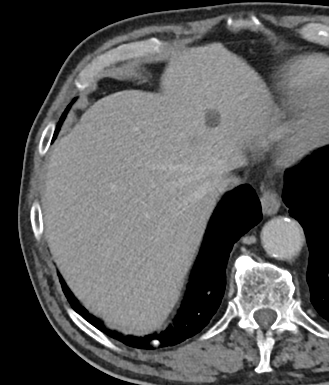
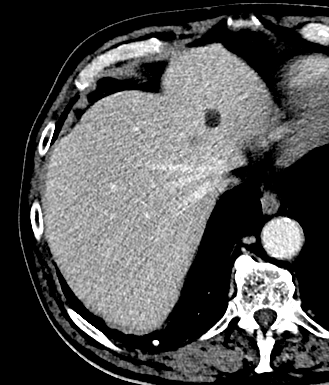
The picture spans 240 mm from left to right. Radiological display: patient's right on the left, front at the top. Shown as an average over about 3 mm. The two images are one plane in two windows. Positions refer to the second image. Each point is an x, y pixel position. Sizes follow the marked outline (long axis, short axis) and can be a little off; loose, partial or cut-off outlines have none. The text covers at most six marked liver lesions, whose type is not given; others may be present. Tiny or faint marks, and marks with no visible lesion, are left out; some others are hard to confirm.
CT abdomen, axial image, soft-tissue window, then liver window.
- Findings: This slice shows a rounded hypoattenuating focal lesion in the left hepatic lobe, about 14 by 12 mm.
- Appearance: It measures about 15 HU against about 85 HU in the liver around it. Its margin is well defined.
- Position: (213, 118).
- Impression: Rounded hypoattenuating focal lesion, 1.4 cm, in the left hepatic lobe.